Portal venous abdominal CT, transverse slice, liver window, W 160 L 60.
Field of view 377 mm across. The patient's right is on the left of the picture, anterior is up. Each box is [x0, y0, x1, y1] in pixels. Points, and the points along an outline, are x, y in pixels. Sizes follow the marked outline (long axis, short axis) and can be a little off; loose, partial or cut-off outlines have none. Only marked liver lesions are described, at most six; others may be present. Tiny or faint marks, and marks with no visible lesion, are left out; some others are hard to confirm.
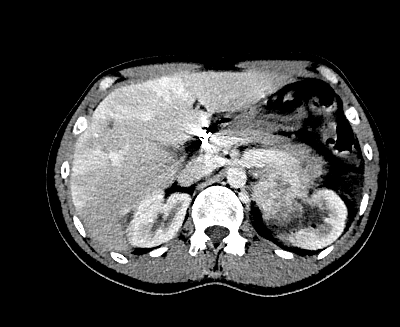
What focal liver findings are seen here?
There is a hypoattenuating lesion in the right lobe, measuring about 8 x 6 mm. It is too small to characterize.
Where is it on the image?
Outline: 109,120 111,120 113,123 111,127 109,127 107,125 107,122.